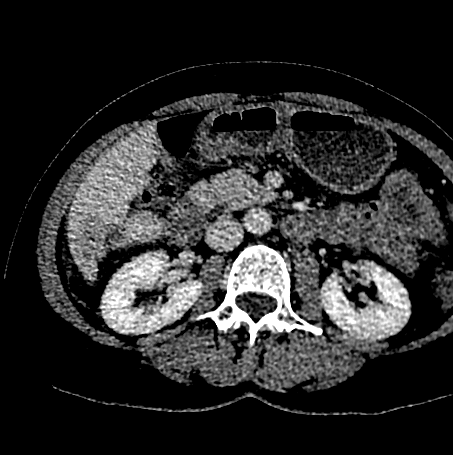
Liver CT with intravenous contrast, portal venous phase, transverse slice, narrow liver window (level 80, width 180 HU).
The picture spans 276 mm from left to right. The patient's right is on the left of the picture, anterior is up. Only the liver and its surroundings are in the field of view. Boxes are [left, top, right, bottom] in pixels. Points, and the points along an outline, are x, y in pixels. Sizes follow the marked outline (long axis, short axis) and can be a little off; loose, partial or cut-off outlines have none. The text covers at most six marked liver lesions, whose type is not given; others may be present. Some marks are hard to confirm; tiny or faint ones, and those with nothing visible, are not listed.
Description: There is a hypoattenuating lesion in the right hepatic lobe. This slice passes near its lower end. Its attenuation is about 70 HU; the adjacent liver is about 95 HU. It is partially enhancing, ranging from about 30 to 95 HU. Position: (98, 233).
Summary: Hypoattenuating lesion in the right hepatic lobe on this slice.